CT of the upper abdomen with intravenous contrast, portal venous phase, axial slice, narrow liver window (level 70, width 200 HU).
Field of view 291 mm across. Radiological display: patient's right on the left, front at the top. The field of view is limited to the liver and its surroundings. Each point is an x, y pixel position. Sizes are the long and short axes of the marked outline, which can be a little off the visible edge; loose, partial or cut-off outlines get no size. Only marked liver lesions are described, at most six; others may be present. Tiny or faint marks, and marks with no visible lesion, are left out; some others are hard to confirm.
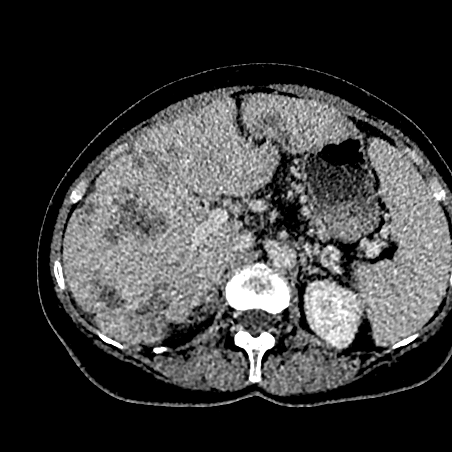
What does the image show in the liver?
There are at least six marked areas on this slice; they are parts of at least three liver lesions. (1a) Hypoattenuating part, 4.2 x 3.4 cm, in the right lobe, at (134, 217). (2a) Hypoattenuating part, in the right lobe, at (153, 311). (3) Hypoattenuating lesion in the left liver lobe, at (271, 127). It is larger on the slices above. (2b) Oval hypoattenuating part, 2.8 x 1.8 cm, in the right hepatic lobe, at (104, 292). (1b) Poorly enhancing, hypoattenuating part in the right hepatic lobe, at (89, 211). (1c) Hypoattenuating part, 1.0 x 0.8 cm, in the liver, at (163, 172).
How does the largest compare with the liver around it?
Part 1a measures about 60 HU against about 95 HU in the liver around it. It is partially enhancing, ranging from about 25 to 95 HU.